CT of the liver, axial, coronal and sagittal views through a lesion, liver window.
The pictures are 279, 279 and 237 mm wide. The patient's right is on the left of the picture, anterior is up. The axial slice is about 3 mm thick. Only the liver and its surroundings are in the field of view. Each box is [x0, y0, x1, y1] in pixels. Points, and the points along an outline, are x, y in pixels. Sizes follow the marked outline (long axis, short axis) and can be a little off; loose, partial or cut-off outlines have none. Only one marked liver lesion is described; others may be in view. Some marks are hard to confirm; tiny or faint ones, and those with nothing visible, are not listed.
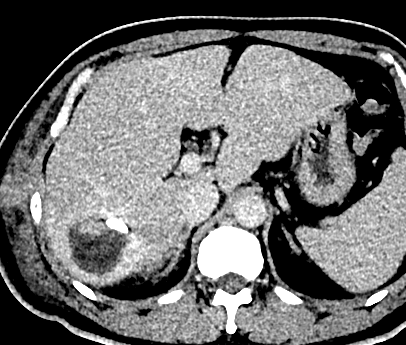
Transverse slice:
There is a round hypoattenuating lesion in the right lobe, toward the back, measuring about 41 by 38 mm. It measures about 20 HU against about 85 HU in the liver around it. Its attenuation is heterogeneous, from about 0 to 75 HU. A markedly hyperattenuating focus of over 500 HU lies within it at (108, 225). Its outline runs through 87,221 106,224 118,229 123,233 125,238 125,244 120,259 111,270 103,274 97,274 83,270 78,266 72,256 69,230 73,225.
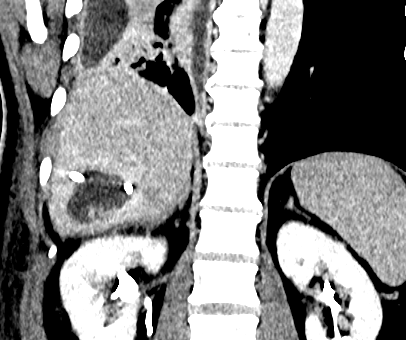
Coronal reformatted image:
46 by 33 mm. Outline: 88,170 104,170 105,172 114,173 115,175 120,176 127,186 126,197 120,207 115,208 100,219 94,219 90,222 80,223 71,219 67,213 67,204 76,186.
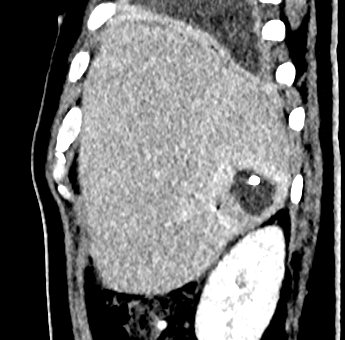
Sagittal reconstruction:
Location on the image: (246, 195).
IMPRESSION: Round hypoattenuating lesion in the right lobe.